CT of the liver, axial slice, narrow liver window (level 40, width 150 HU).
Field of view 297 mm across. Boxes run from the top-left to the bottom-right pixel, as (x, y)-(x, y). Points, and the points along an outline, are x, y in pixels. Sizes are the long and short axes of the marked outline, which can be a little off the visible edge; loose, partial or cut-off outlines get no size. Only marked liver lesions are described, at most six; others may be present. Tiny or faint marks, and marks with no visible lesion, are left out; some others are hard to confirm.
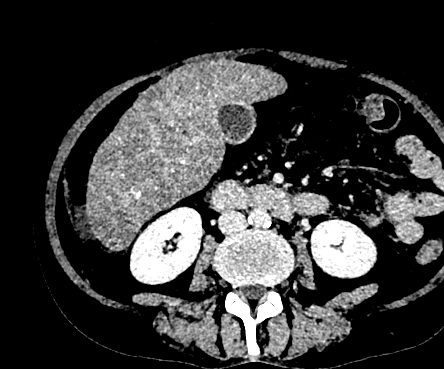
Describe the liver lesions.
This slice shows a rounded mildly hypoattenuating lesion in the right liver lobe, subcapsular. It is larger on the slices above.
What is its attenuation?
It is hypoattenuating to the liver parenchyma by about 10 HU (40 versus 50 HU).
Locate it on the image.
It lies at (116, 226).